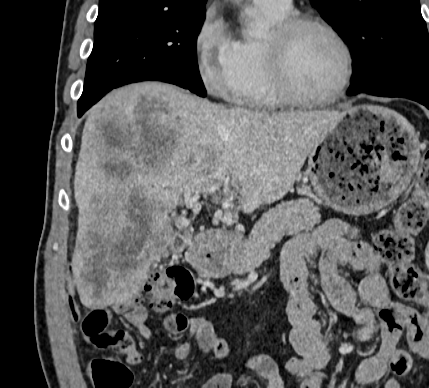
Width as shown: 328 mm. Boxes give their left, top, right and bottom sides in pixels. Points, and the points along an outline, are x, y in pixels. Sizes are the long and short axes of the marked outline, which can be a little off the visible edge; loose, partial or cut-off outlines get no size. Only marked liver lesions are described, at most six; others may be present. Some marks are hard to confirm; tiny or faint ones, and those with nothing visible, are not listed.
Abdominal CT with intravenous contrast, portal venous phase, coronal reformatted image, soft-tissue window, W 350 L 50.
FINDINGS: One marked liver lesion appears as four separate parts on this plane. (1a) Hypoattenuating part, 94 by 70 mm, in the right lobe, outline (139, 185) (163, 206) (163, 217) (172, 234) (171, 241) (140, 272) (139, 280) (131, 292) (107, 295) (100, 299) (91, 298) (80, 277) (81, 240) (88, 229) (86, 208) (96, 193) (104, 189) (116, 188) (121, 192) (126, 192). (1b) Hypoattenuating part, 75 by 64 mm, mostly in the right hepatic lobe, outline (142, 94) (160, 98) (166, 104) (168, 113) (165, 118) (171, 121) (173, 126) (177, 129) (180, 136) (179, 143) (161, 170) (154, 171) (145, 169) (130, 181) (114, 184) (108, 181) (99, 167) (100, 157) (93, 145) (95, 121) (104, 111) (115, 110) (129, 114) (137, 98). (1c) Hypoattenuating part, in the liver, at (210, 157). (1d) Poorly enhancing, hypoattenuating part, 10 by 7 mm, in the liver, outline (190, 154) (193, 155) (194, 161) (191, 164) (185, 164) (185, 158) (187, 155). Part 1a is hypoattenuating to the liver parenchyma by about 35 HU (50 versus 85 HU). It enhances only in part, measuring from about 15 to 85 HU.